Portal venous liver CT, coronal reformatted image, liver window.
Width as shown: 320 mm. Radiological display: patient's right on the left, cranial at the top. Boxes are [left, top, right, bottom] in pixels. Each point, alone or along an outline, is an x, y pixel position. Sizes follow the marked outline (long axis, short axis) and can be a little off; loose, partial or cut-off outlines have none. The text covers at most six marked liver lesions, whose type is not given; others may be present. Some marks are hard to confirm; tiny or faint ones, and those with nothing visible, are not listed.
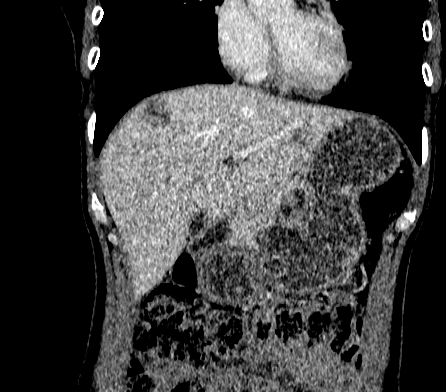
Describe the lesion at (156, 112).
Hypoattenuating lesion in the liver, about 22 by 19 mm. Its attenuation is about 65 HU; the adjacent liver is about 100 HU.
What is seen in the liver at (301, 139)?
Hypoattenuating lesion in the left liver lobe. Its attenuation is about 75 HU; the adjacent liver is about 100 HU.